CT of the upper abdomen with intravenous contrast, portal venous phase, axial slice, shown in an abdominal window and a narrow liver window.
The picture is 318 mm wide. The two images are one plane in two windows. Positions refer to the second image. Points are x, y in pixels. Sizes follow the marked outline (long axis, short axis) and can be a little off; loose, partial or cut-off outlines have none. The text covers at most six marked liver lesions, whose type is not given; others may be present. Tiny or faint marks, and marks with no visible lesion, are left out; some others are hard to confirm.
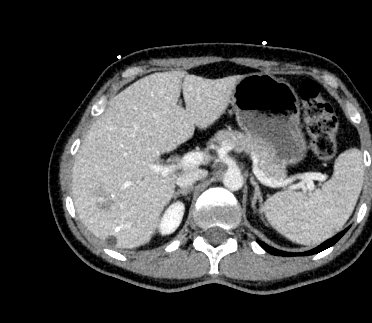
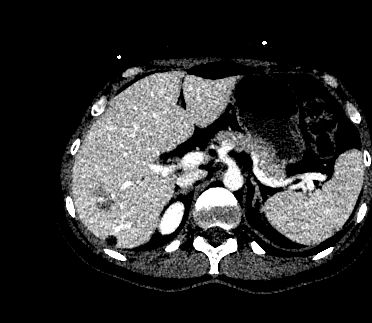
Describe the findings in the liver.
Two marked liver lesions are seen on this slice. (1) 2.2 x 1.6 cm oval hypoattenuating lesion in the right liver lobe, at (105, 201). (2) 1.1 x 1.0 cm round hypoattenuating focal lesion in the right hepatic lobe, toward the back, at (110, 242).
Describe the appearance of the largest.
Lesion 1 measures about 105 HU against about 140 HU in the liver around it.